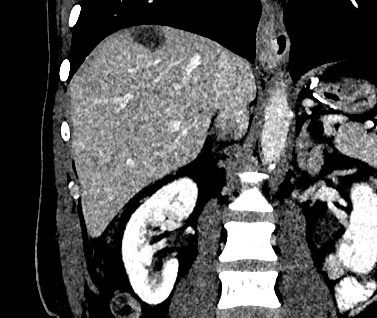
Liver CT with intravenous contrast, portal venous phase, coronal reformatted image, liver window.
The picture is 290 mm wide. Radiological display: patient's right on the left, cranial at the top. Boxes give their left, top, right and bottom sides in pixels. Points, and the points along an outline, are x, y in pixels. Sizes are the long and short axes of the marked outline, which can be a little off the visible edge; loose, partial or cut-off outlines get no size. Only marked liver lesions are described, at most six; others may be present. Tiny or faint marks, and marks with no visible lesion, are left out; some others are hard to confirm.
Oval hypoattenuating focal lesion in the right liver lobe, abutting the liver capsule, about 27 by 19 mm. It is hypoattenuating to the liver parenchyma by about 70 HU (40 versus 110 HU). It is well defined. Its edge follows (138, 26) (154, 26) (161, 29) (165, 38) (162, 46) (151, 50) (135, 42) (132, 39) (130, 33) (132, 29).